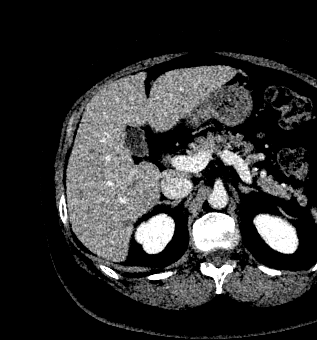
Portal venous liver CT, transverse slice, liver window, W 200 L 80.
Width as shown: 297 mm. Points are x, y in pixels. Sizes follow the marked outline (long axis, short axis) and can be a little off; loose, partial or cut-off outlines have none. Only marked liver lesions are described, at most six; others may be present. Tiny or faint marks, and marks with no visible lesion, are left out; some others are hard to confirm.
On this image: There is a hypoattenuating lesion in the right lobe, posteriorly. It lies at (125, 223).
Impression: Hypoattenuating lesion in the right lobe on this slice.